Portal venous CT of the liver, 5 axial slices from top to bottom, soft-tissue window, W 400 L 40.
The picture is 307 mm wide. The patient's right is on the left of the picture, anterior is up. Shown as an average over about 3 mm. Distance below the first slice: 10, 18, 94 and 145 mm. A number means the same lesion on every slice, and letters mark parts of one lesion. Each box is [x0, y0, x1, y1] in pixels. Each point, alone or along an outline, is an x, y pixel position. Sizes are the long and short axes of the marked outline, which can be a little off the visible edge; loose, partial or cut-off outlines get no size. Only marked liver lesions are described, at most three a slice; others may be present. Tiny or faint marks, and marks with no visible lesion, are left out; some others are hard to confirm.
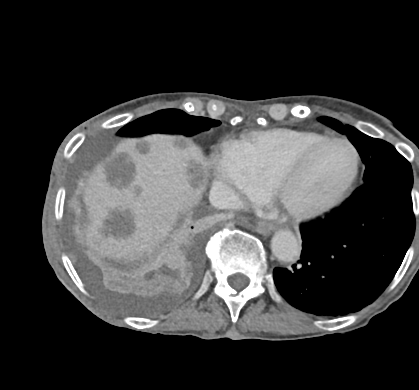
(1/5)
This slice shows six marked areas, which belong to four liver lesions. (1a) Round poorly enhancing, hypoattenuating part in the right hepatic lobe, at (119, 169). It is larger on the slices below. (1b) Round poorly enhancing, hypoattenuating part, in the right lobe, at (119, 223). This slice passes near its upper end. (2) Ovoid poorly enhancing, hypoattenuating lesion, in the liver, at (197, 173). It is larger on the slices below. Part 1a is hypoattenuating to the liver parenchyma by about 70 HU (35 versus 105 HU).
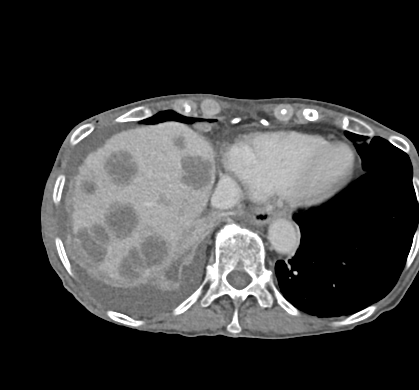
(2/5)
This slice shows at least six marked areas, which belong to at least three liver lesions. (1a) Lobulated hypoattenuating, poorly enhancing part, 55 by 28 mm overall, in the right hepatic lobe, outline 114,203 128,204 134,209 138,217 137,229 123,238 112,237 106,246 106,255 98,265 90,266 82,263 81,259 71,248 75,240 76,232 81,228 88,228 101,223 104,220 108,207. (1b) 43 by 26 mm hypoattenuating, poorly enhancing part in the right hepatic lobe, posteriorly, within [118, 233, 170, 280]. (1c) 26 by 26 mm rounded poorly enhancing, hypoattenuating part in the right hepatic lobe, within [103, 150, 137, 185]. Part 1a is hypoattenuating to the liver parenchyma by about 60 HU (40 versus 100 HU). It may consist of adjoining lesions.
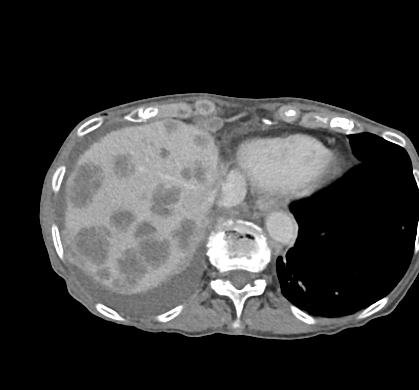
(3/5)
There are eight marked areas on this slice; they are parts of four liver lesions. (1a) Large hypoattenuating, poorly enhancing part, in the right hepatic lobe, at (90, 246). (1b) 36 by 24 mm ovoid hypoattenuating, poorly enhancing part in the right hepatic lobe, within [68, 161, 105, 207]. (1c) 26 by 21 mm hypoattenuating, poorly enhancing part in the right hepatic lobe, within [150, 185, 179, 216]. Part 1a's attenuation is about 45 HU; the adjacent liver is about 100 HU. It may consist of adjoining lesions.
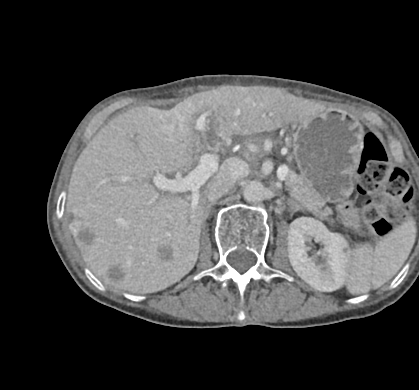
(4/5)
Three focal liver lesions are marked on this slice. (1) Hypoattenuating, poorly enhancing lesion, in the right hepatic lobe, at (85, 236). It is larger on the slices above. (3) 13 by 12 mm round hypoattenuating, poorly enhancing focal lesion in the right lobe, posteriorly, within [107, 265, 124, 281]. (4) Rounded poorly enhancing, hypoattenuating focal lesion, 12 by 11 mm, in the right lobe, posteriorly, within [158, 246, 172, 260]. Lesion 1 is hypoattenuating to the liver parenchyma by about 50 HU (50 versus 100 HU).
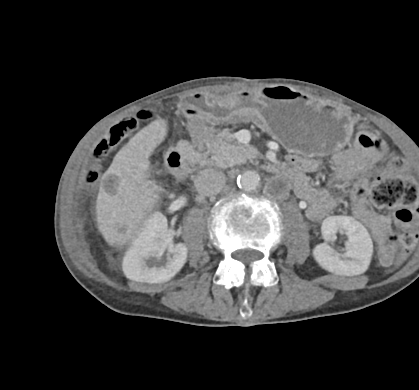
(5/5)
Two marked liver lesions are seen on this slice. (5) Rounded poorly enhancing, hypoattenuating lesion, 15 by 14 mm, in the right hepatic lobe, within [102, 175, 119, 194]. (6) Hypoattenuating lesion, 8 mm, in the right lobe, within [117, 224, 127, 233]. Lesion 5 is hypoattenuating to the liver parenchyma by about 55 HU (45 versus 100 HU).
Impression: The scan holds more than 15 marked liver lesions.